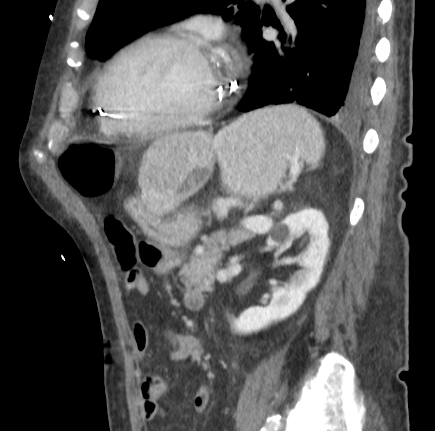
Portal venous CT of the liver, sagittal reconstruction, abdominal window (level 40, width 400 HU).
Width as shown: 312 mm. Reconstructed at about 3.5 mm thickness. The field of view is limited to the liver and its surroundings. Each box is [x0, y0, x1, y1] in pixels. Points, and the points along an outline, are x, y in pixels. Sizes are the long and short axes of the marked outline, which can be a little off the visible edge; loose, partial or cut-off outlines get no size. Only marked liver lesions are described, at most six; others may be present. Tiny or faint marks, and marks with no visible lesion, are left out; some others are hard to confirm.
- Findings: Hypoattenuating mass lesion in the left liver lobe.
- Appearance: It measures about 100 HU against about 120 HU in the liver around it. It shows heterogeneous contrast enhancement, from about 50 to 120 HU.
- Position: (171, 168).
- Impression: Hypoattenuating mass lesion in the left liver lobe.